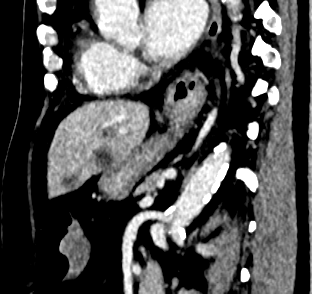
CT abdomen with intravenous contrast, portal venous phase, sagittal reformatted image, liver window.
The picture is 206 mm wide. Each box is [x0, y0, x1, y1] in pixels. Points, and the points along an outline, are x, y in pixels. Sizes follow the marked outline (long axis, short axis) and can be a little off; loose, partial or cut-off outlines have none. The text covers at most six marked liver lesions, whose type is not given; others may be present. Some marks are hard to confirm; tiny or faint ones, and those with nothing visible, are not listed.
Two marked liver lesions are seen on this plane. (1) Lobulated poorly enhancing, hypoattenuating lesion in the left lobe, at (103, 156). (2) 1.2 x 1.1 cm rounded poorly enhancing, hypoattenuating focal lesion in the left lobe, abutting the liver capsule, outline 68,173 77,174 79,181 75,187 67,188 62,184 63,177. Lesion 1's attenuation is about 45 HU; the adjacent liver is about 90 HU. Its outline is notched, as when neighboring lesions touch.